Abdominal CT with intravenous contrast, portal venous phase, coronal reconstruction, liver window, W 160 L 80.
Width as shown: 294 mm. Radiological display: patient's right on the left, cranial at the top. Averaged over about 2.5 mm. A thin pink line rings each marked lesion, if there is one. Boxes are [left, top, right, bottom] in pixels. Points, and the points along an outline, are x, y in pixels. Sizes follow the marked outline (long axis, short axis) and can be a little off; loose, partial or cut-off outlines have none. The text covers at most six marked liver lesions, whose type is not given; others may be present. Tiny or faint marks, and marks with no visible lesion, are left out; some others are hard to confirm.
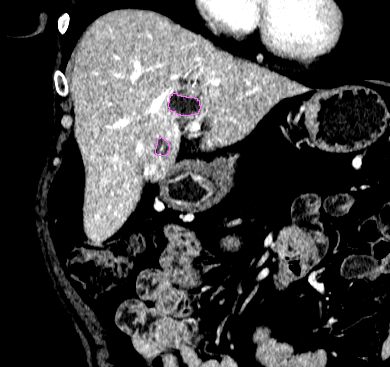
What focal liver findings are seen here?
Two focal liver lesions are marked on this plane. (1) Oval hypoattenuating lesion, 2.4 x 1.4 cm, in the liver, at (185, 106). (2) 1.3 x 1.0 cm hypoattenuating focal lesion in the right hepatic lobe, at (162, 148).
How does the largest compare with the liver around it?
Lesion 1 is hypoattenuating to the liver parenchyma by about 90 HU (25 versus 115 HU). Its margin is well defined.